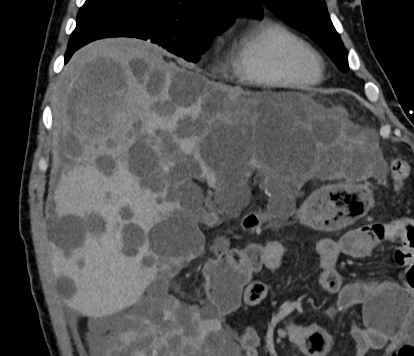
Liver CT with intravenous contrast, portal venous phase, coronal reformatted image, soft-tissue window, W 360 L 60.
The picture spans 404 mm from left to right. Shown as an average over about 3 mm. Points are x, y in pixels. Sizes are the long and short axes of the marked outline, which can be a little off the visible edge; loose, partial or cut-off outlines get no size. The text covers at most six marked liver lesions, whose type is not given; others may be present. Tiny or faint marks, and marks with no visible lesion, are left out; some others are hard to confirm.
- Findings: There are 11 marked areas on this plane; they are parts of four liver lesions. (1a) Large hypoattenuating part, in the left lobe, subcapsular, at (290, 143). (1b) Hypoattenuating part mostly in the right hepatic lobe, 11.7 x 4.9 cm overall, at (95, 95). (1c) Lobulated hypoattenuating part in the right lobe, 5.9 x 4.2 cm overall, at (69, 232). (1d) Lobulated hypoattenuating part, 5.0 x 2.5 cm overall, in the liver, at (133, 237). (1e) Hypoattenuating part, 4.4 x 2.4 cm, mainly in the left lobe, at (156, 78). (2) Hypoattenuating lesion, 2.5 x 2.0 cm, in the right liver lobe, at (65, 287).
- Appearance: Part 1a's attenuation is about 15 HU; the adjacent liver is about 70 HU. It could be a cluster of lesions or two adjacent lesions that have merged.
- Impression: Multiple liver lesions in both lobes. All are hypoattenuating to the liver.